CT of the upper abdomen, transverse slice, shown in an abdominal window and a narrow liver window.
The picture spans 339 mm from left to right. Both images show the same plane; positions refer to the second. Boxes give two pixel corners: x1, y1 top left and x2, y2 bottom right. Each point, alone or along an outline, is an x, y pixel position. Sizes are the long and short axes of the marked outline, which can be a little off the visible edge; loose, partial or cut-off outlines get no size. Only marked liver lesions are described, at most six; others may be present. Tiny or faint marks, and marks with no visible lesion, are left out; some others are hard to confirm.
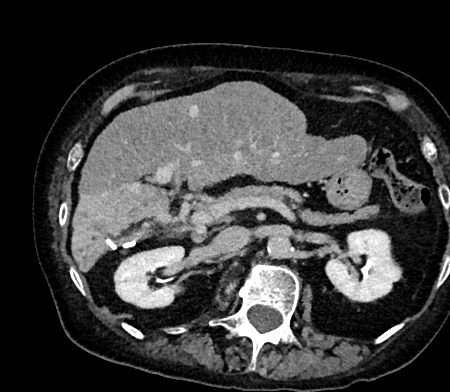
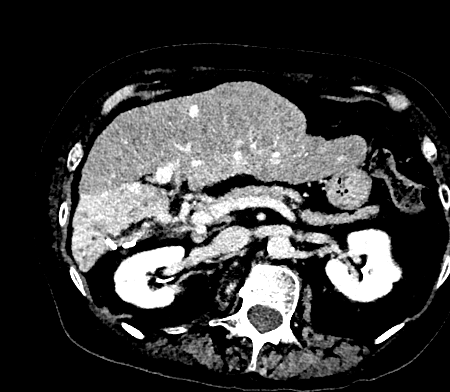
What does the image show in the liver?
There is a hyperattenuating lesion in the liver, measuring about 5 mm. At this size it is too small to characterize.
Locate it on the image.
Location on the image: x1=191 y1=107 x2=196 y2=113.